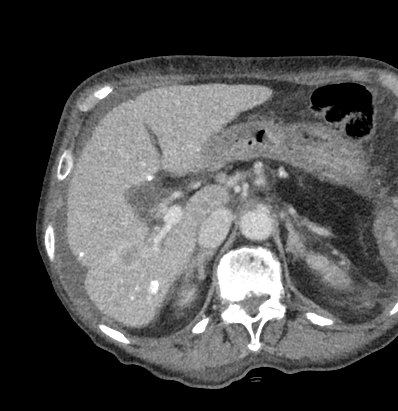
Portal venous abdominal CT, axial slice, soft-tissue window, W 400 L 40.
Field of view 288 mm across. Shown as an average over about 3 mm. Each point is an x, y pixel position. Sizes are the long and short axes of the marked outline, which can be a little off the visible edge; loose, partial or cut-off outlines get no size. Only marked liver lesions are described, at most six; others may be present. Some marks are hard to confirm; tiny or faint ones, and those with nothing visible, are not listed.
On this image: This slice shows two marked liver lesions. (1) Oval hypoattenuating focal lesion, in the right hepatic lobe, at (129, 255). It is larger on the slices below. (2) Hyperattenuating focal lesion, 9 by 6 mm, in the right lobe, posteriorly, at (153, 285). At this size, lesion 2 is too small to characterize. Lesion 1 measures about 75 HU against about 110 HU in the liver around it.
Conclusion: Two liver lesions in the right lobe on this slice.